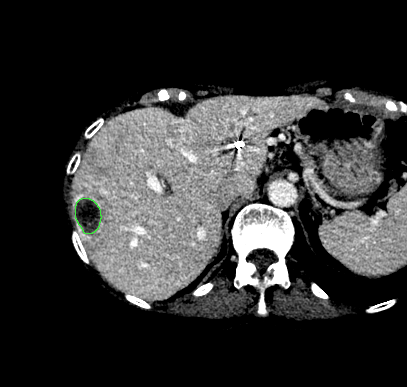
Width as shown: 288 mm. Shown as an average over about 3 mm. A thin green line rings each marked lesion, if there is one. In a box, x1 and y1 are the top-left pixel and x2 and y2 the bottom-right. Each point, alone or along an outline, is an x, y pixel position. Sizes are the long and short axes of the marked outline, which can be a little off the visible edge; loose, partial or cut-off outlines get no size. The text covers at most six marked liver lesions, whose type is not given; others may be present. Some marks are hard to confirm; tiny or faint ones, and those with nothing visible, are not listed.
CT of the liver, portal venous phase, axial image, liver window, W 180 L 110.
FINDINGS: This slice shows an ovoid poorly enhancing, hypoattenuating lesion in the right lobe, about 25 x 17 mm. Its attenuation is about 40 HU; the adjacent liver is about 125 HU.
Summary: Ovoid poorly enhancing, hypoattenuating lesion in the right lobe, 2.5 cm on this slice.